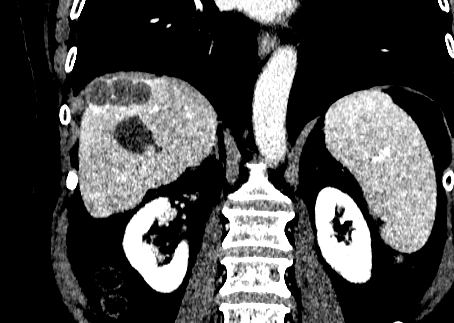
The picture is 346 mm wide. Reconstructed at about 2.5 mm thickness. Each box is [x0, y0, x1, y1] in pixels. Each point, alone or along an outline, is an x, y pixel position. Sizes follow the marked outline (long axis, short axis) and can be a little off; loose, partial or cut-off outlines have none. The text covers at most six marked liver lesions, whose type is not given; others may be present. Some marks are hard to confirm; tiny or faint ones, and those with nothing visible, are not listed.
Abdominal CT with intravenous contrast, portal venous phase, coronal reformatted image, liver window.
FINDINGS: This plane shows two marked liver lesions. (1) Hypoattenuating, poorly enhancing mass lesion, 50 x 22 mm, in the right lobe, abutting the liver capsule, outline 99,77 101,77 102,79 112,80 117,79 118,77 128,77 132,80 142,81 143,83 148,85 150,89 150,97 148,101 143,104 92,104 90,103 86,95 87,88 91,81 94,79 98,79. (2) Round hypoattenuating lesion, 32 x 27 mm, in the right hepatic lobe, outline 132,116 137,116 140,119 146,128 150,131 153,139 152,145 149,146 143,153 132,153 131,151 124,149 115,138 115,127 118,123 123,119. Lesion 1's attenuation is about 60 HU; the adjacent liver is about 115 HU.
Conclusion: Two liver lesions in the right lobe, the largest 5.0 cm on this plane.